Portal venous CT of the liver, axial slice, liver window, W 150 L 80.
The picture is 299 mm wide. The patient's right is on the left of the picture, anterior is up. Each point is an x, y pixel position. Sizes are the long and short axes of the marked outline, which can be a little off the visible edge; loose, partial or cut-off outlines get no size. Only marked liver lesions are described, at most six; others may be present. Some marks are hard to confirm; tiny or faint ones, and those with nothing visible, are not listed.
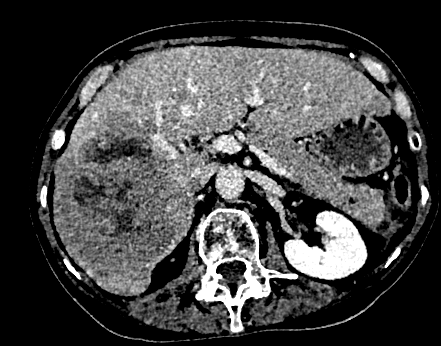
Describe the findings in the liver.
Lobulated hypoattenuating lesion mainly in the right lobe, about 110 by 82 mm overall.
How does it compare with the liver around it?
It measures about 60 HU against about 90 HU in the liver around it. It is partially enhancing, ranging from about 25 to 85 HU. It could be a cluster of lesions or two adjacent lesions that have merged.